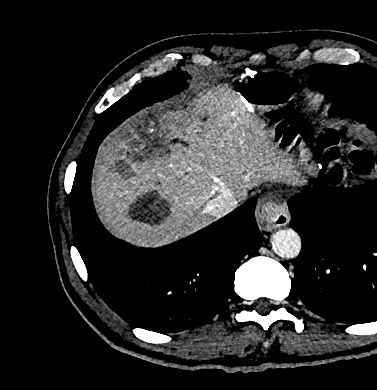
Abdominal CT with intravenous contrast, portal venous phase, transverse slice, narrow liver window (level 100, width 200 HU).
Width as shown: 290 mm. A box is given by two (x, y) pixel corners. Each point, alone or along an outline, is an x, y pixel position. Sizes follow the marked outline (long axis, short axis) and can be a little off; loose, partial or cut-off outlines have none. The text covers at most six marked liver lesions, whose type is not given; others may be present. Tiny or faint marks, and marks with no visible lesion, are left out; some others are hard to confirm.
Three marked liver lesions are seen on this slice. (1) Lobulated hypoattenuating mass mainly in the right lobe, at (148, 136). (2) Hypoattenuating mass, 3.3 x 2.6 cm, in the right hepatic lobe, outline (151, 191) (156, 192) (168, 202) (168, 216) (163, 221) (157, 224) (149, 224) (131, 218) (128, 214) (130, 205) (139, 196). (3) 0.6 cm hypoattenuating lesion in the liver, within (200, 115)-(207, 121). Lesion 1's attenuation is about 70 HU; the adjacent liver is about 105 HU. Its outline is notched, as when neighboring lesions touch.